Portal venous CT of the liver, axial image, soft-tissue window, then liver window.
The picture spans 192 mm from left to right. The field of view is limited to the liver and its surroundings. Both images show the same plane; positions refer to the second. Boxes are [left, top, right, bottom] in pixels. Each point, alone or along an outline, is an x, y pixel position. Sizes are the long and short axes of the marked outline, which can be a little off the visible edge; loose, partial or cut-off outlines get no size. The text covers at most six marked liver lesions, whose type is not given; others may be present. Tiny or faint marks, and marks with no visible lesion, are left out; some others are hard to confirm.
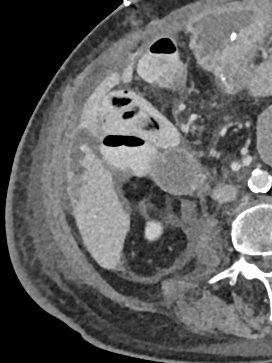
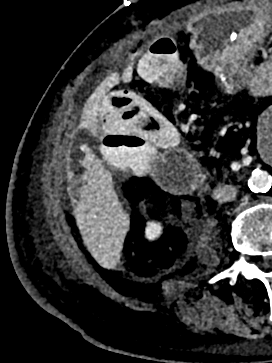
Description: This slice shows a hypoattenuating lesion in the right lobe. It measures about 45 HU against about 100 HU in the liver around it. It enhances only in part, measuring from about 15 to 90 HU. It could be a cluster of lesions or two adjacent lesions that have merged. Location on the image: (77, 152).
Impression: Hypoattenuating lesion in the right lobe on this slice.